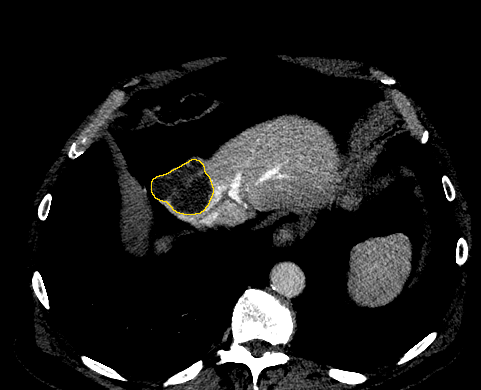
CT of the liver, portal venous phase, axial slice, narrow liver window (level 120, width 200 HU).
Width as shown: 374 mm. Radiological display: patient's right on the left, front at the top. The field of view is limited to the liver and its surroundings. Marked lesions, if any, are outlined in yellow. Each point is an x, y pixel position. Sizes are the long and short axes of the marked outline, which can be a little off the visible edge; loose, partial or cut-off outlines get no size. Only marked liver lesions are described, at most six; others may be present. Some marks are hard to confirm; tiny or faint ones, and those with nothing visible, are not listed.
On this image: There is a rounded hypoattenuating, poorly enhancing lesion in the liver, subcapsular, measuring about 4.8 x 4.2 cm. Its attenuation is about 40 HU; the adjacent liver is about 125 HU.
Conclusion: Rounded hypoattenuating, poorly enhancing lesion in the liver, 4.8 cm on this slice.